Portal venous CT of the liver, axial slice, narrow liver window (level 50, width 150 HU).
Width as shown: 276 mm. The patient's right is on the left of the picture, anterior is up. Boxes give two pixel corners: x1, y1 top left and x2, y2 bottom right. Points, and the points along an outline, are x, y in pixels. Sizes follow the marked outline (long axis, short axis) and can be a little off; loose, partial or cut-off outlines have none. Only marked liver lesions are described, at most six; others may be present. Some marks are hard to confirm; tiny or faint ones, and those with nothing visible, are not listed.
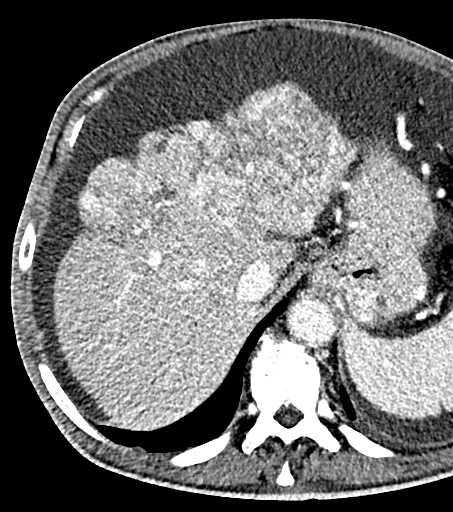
There is a large lobulated lesion with heterogeneous contrast enhancement mainly in the left lobe. Its values run from about 50 to 110 HU. Its outline is notched, as when neighboring lesions touch. Position: (275, 147).